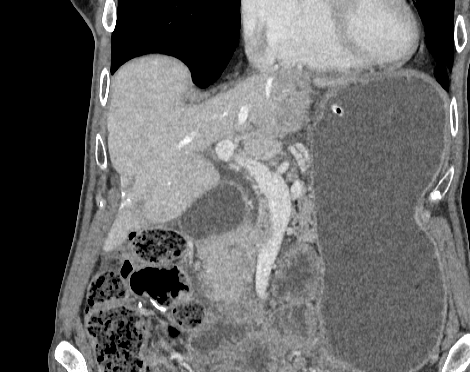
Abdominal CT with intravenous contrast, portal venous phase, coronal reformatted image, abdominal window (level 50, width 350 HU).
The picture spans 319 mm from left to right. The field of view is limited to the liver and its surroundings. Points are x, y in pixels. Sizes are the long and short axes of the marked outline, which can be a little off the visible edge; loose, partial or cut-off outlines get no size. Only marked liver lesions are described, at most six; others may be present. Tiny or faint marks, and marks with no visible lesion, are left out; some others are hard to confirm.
On this image: There is a hypoattenuating lesion in the liver, measuring about 39 x 26 mm. It is hypoattenuating to the liver parenchyma by about 20 HU (85 versus 105 HU).
Conclusion: Hypoattenuating lesion in the liver, 3.9 cm on this plane.